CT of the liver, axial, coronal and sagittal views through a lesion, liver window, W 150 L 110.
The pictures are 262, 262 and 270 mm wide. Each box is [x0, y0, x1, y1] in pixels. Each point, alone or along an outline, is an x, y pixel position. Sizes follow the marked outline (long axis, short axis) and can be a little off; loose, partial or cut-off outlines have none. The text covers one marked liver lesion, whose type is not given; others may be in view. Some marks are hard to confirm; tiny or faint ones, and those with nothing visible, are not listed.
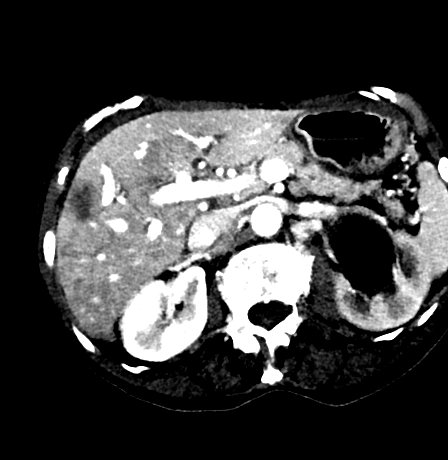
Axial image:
Hypoattenuating focal lesion in the right lobe. It measures about 80 HU against about 135 HU in the liver around it. Position: (84, 201).
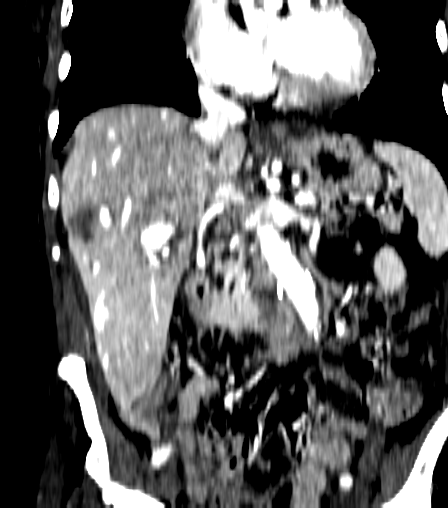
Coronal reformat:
2.4 x 2.0 cm. Location on the image: [68, 205, 100, 242].
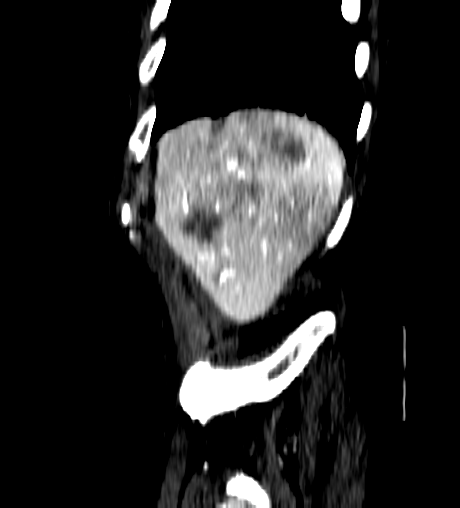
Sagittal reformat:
2.5 x 2.4 cm. It lies within [182, 205, 220, 242].
Summary: Hypoattenuating focal lesion in the right lobe.